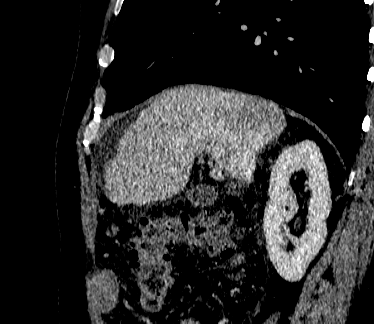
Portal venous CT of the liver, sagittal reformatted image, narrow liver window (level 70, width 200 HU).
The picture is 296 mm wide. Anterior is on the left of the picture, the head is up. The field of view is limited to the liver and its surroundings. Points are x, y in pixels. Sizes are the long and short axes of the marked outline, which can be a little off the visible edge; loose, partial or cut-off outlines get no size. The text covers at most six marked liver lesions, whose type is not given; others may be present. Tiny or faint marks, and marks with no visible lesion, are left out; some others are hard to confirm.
{"findings": "Hypoattenuating mass mainly in the right lobe, subcapsular.", "appearance": "It measures about 70 HU against about 90 HU in the liver around it.", "position": "(246, 116).", "impression": "Hypoattenuating mass mainly in the right lobe."}